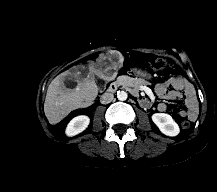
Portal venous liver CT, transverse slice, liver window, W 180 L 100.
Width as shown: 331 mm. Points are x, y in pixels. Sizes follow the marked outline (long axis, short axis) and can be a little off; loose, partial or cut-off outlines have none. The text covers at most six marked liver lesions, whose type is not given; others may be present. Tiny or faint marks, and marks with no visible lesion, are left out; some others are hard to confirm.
On this image: Lobulated hypoattenuating lesion in the liver, about 96 by 35 mm overall. It measures about 70 HU against about 100 HU in the liver around it. It could be a cluster of lesions or two adjacent lesions that have merged.
Summary: Lobulated hypoattenuating lesion, 9.6 cm, in the liver.